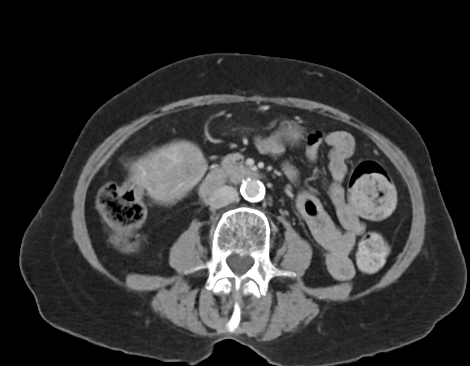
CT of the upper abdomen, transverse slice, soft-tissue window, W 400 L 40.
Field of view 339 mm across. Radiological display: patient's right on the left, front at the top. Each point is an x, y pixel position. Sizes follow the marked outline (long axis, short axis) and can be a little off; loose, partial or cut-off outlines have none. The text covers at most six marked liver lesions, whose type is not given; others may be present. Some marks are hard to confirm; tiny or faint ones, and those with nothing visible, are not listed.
Lesion mostly in the right hepatic lobe. This slice passes near its lower end. Position: (170, 171).